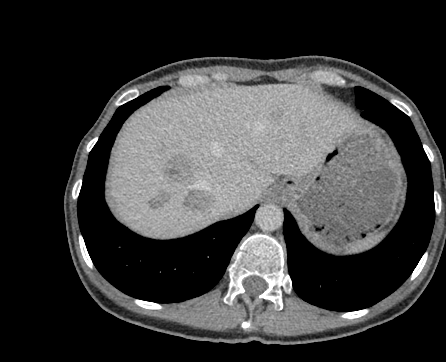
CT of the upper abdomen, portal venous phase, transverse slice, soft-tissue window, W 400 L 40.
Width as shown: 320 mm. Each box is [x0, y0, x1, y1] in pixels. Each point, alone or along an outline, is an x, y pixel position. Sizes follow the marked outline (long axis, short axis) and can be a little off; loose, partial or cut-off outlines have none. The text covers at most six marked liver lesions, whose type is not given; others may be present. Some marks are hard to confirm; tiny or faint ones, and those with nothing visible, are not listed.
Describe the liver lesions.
This slice shows at least four marked areas, which belong to at least three liver lesions. (1) Rounded hypoattenuating lesion, 24 by 21 mm, in the liver, outline 174,154 181,154 190,160 193,174 189,181 184,183 176,183 171,181 164,173 167,157. (2a) 22 by 16 mm ovoid hypoattenuating part in the liver, outline 189,190 203,190 209,193 213,198 211,205 202,211 192,210 186,207 183,204 183,200. (2b) 18 by 10 mm oval hypoattenuating part in the right liver lobe, outline 160,192 169,193 171,195 170,199 161,207 150,207 150,199. (3) Hypoattenuating focal lesion, in the left lobe, at (276, 115). This slice passes near its lower end.
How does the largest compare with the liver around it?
Lesion 1 measures about 70 HU against about 100 HU in the liver around it.